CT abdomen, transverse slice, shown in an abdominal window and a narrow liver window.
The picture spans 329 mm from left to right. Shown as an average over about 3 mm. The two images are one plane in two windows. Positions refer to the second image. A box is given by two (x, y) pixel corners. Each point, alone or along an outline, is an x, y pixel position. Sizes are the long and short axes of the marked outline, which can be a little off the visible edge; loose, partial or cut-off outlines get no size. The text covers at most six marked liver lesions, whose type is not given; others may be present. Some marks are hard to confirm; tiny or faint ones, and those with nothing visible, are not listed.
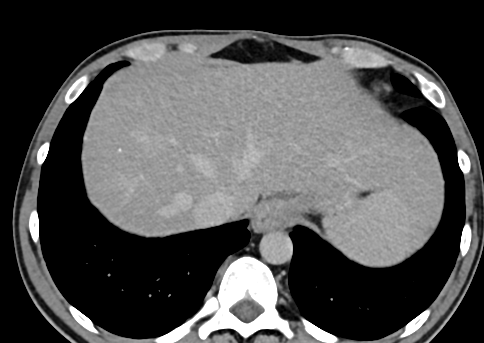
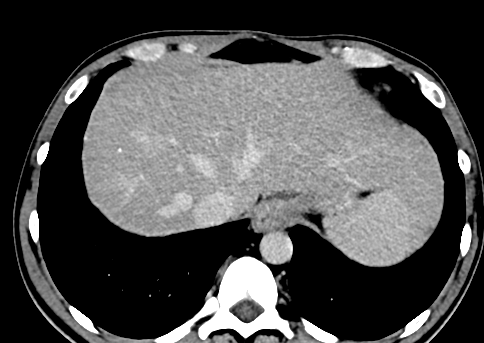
A faintly hyperattenuating focal lesion is seen in the right hepatic lobe. It is hyperattenuating to the liver parenchyma by about 15 HU (100 versus 85 HU). Position: (127, 182).